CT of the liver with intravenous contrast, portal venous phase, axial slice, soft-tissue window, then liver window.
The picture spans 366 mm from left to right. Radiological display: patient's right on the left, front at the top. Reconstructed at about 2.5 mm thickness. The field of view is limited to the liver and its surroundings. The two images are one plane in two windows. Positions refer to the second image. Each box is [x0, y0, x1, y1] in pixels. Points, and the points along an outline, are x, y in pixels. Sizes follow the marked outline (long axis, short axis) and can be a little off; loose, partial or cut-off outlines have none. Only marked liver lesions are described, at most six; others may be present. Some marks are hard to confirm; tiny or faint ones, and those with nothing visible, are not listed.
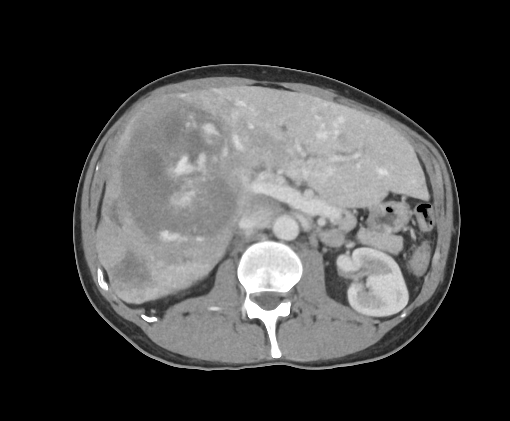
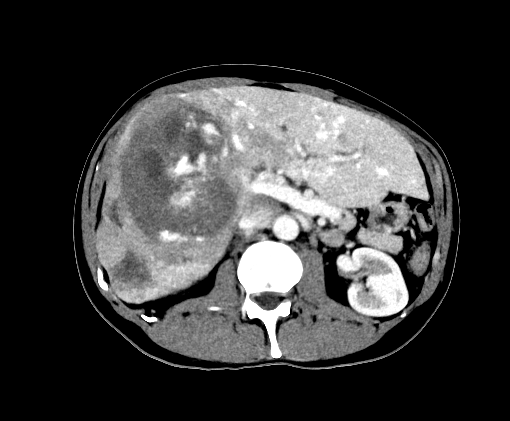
Three focal liver lesions are marked on this slice. (1) Large hypoattenuating lesion, mainly in the right lobe, at (172, 200). (2) Round poorly enhancing, hypoattenuating mass lesion, 30 x 26 mm, in the right liver lobe, outline 128,251 136,253 143,258 147,264 150,281 143,287 124,287 117,283 111,275 111,269. (3) Lobulated slightly hypoattenuating lesion, mainly in the left lobe, at (259, 139). It is larger on the slices above. Lesion 1 is hypoattenuating to the liver parenchyma by about 35 HU (60 versus 95 HU). It enhances unevenly, from about 40 to 120 HU.